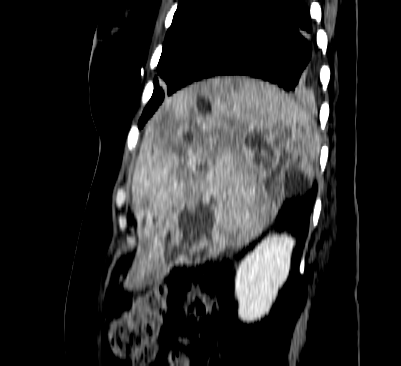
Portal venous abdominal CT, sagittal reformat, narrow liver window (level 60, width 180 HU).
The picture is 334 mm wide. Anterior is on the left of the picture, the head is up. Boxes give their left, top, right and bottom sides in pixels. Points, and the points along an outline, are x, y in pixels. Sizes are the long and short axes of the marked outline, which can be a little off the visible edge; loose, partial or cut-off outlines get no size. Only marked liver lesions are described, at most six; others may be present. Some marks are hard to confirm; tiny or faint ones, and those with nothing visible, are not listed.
There are at least four marked areas on this plane; they are parts of at least three liver lesions. (1) Large hypoattenuating mass, in the right hepatic lobe, at (278, 154). (2) 65 x 43 mm hypoattenuating mass in the right liver lobe, within left=160, top=201, right=218, bottom=263. (3a) Hypoattenuating part, in the right liver lobe, anteriorly, at (141, 205). Only its margin lies in this plane. (3b) Hypoattenuating part, in the right lobe, at (155, 218). This plane passes near its edge. Lesion 1 is hypoattenuating to the liver parenchyma by about 25 HU (50 versus 75 HU). It is partially enhancing, ranging from about 5 to 75 HU. It could be a cluster of lesions or two adjacent lesions that have merged.